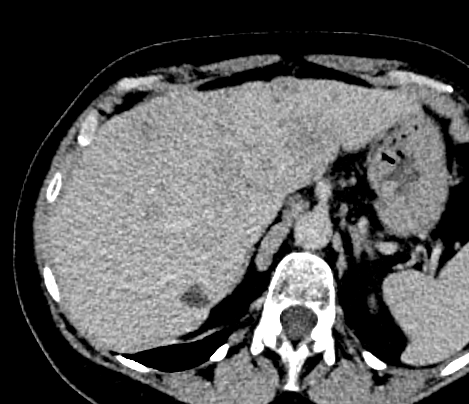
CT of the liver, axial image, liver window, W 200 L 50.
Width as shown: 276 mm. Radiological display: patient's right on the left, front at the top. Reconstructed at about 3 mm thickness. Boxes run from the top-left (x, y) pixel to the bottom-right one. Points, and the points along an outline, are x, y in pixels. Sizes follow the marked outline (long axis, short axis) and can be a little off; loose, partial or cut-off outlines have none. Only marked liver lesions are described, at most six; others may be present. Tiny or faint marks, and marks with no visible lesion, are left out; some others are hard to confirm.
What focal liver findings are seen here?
At least three marked liver lesions are seen on this slice. (1) Mildly hypoattenuating focal lesion in the left lobe, at (309, 135). (2) 1.7 x 1.4 cm round hypoattenuating focal lesion in the right hepatic lobe, toward the back, within (181, 284) to (208, 307). (3) Round faintly hypoattenuating lesion, in the right liver lobe, toward the front, at (148, 128). It is larger on the slices below.
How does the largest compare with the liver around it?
Lesion 1 measures about 65 HU against about 80 HU in the liver around it.